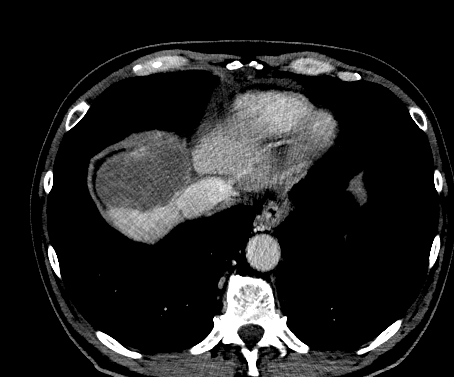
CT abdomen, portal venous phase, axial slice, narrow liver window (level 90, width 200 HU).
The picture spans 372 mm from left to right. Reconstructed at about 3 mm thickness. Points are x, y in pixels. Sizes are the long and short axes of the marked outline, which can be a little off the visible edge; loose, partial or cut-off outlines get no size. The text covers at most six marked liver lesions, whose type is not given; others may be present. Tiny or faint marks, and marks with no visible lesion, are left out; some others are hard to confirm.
There is a poorly enhancing, hypoattenuating mass mainly in the right lobe, measuring about 80 x 54 mm. Its attenuation is about 60 HU; the adjacent liver is about 115 HU.